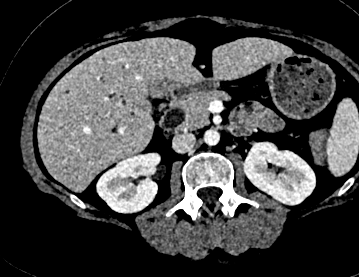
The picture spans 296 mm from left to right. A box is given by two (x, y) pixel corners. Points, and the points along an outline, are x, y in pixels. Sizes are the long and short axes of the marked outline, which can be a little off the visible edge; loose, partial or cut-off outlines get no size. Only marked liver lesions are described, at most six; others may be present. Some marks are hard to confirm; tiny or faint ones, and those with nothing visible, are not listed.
CT of the liver, portal venous phase, axial slice, liver window, W 180 L 80.
- Findings: There is a hypoattenuating lesion in the liver. It is larger on the slices above.
- Appearance: It measures about 70 HU against about 95 HU in the liver around it.
- Position: (164, 86).
- Impression: Hypoattenuating lesion in the liver.